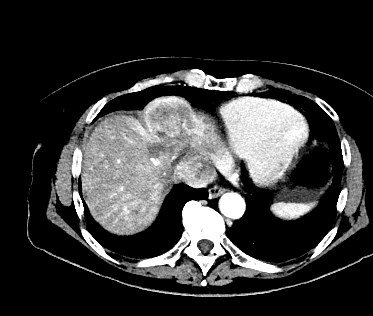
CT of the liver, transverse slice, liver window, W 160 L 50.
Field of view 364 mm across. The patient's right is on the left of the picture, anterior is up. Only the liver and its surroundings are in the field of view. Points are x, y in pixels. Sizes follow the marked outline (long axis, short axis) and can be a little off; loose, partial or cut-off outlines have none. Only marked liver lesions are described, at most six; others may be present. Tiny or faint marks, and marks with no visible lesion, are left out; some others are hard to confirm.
Findings: This slice shows a large heterogeneous lesion in the liver. Its attenuation is heterogeneous, from about 45 to 105 HU. It could be a cluster of lesions or two adjacent lesions that have merged. It lies at (174, 124).
IMPRESSION: Large heterogeneous lesion in the liver.